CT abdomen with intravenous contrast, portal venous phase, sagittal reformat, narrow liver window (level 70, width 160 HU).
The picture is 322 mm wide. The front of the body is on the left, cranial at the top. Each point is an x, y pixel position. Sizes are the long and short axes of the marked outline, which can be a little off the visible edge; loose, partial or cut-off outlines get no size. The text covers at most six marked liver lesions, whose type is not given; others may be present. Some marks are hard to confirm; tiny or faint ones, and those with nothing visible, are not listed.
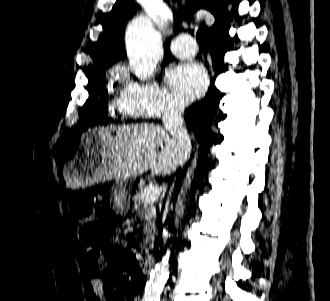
This plane shows two marked liver lesions. (1) Hypoattenuating lesion in the left hepatic lobe, at (83, 159). (2) Hypoattenuating lesion, 4 mm, in the left hepatic lobe, at (113, 133). Lesion 2 is too small to characterize. Lesion 1 is hypoattenuating to the liver parenchyma by about 45 HU (25 versus 70 HU). Its attenuation is heterogeneous.